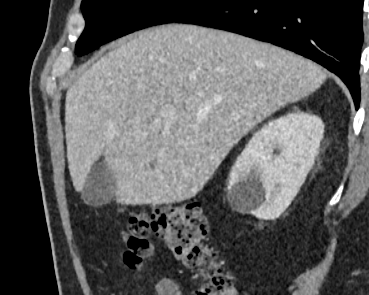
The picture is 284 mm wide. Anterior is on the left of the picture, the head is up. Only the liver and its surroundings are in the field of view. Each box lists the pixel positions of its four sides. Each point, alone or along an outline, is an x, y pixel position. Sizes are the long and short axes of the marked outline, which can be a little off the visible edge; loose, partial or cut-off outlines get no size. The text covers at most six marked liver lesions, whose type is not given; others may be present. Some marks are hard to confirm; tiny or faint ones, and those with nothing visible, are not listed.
Abdominal CT, portal venous phase, sagittal reformatted image, abdominal window (level 40, width 400 HU).
On this image: Hypoattenuating lesion in the right lobe, about 8 by 6 mm. It is too small to characterize. It lies within left=149, top=160, right=156, bottom=168.
IMPRESSION: Hypoattenuating lesion, 8 mm, in the right lobe.